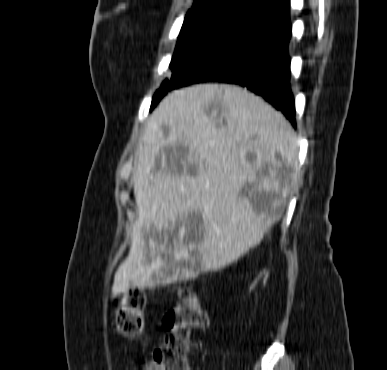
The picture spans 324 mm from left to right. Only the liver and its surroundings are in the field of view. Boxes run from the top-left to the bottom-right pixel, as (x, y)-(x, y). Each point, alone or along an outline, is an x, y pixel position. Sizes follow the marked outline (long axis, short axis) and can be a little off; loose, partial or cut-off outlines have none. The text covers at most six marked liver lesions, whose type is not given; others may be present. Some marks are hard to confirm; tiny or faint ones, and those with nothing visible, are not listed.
Liver CT, sagittal reformat, soft-tissue window.
FINDINGS: This plane shows six marked areas, which belong to four liver lesions. (1) Large lobulated hypoattenuating lesion, in the right lobe, at (172, 250). (2a) Lobulated hypoattenuating part, 63 by 49 mm overall, in the right hepatic lobe, outline (246, 149) (253, 149) (258, 161) (272, 158) (275, 152) (282, 152) (291, 161) (292, 184) (285, 194) (281, 214) (272, 220) (265, 220) (260, 214) (256, 214) (248, 200) (238, 196) (240, 188) (249, 181) (255, 169) (252, 163) (245, 160). (3a) Hypoattenuating part, 46 by 33 mm, in the right lobe, outline (168, 140) (171, 140) (172, 143) (173, 140) (186, 140) (201, 158) (205, 158) (204, 169) (199, 175) (195, 175) (194, 178) (189, 178) (188, 175) (186, 178) (174, 178) (173, 175) (166, 175) (165, 172) (163, 175) (161, 172) (152, 172) (160, 146) (167, 143). (4) 27 by 19 mm hypoattenuating lesion in the right hepatic lobe, outline (212, 98) (220, 98) (220, 100) (223, 101) (223, 103) (225, 104) (224, 115) (227, 122) (226, 127) (216, 127) (214, 122) (211, 121) (211, 119) (208, 118) (207, 115) (205, 115) (204, 112) (205, 104) (207, 104) (208, 101) (211, 101). (3b) 11 by 8 mm hypoattenuating part in the right lobe, outline (161, 125) (169, 125) (170, 128) (169, 136) (164, 136) (163, 131) (161, 130). (2b) Hypoattenuating part, 6 by 4 mm, in the right lobe, toward the back, outline (255, 134) (257, 139) (251, 139) (251, 137) (254, 137). Lesion 1 is hypoattenuating to the liver parenchyma by about 60 HU (45 versus 105 HU). It is heterogeneous, ranging from about 15 to 105 HU. Its outline is notched, as when neighboring lesions touch.
IMPRESSION: Multiple liver lesions in the right lobe. All are hypoattenuating to the liver.